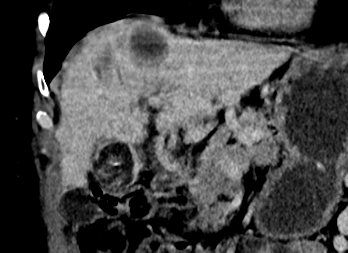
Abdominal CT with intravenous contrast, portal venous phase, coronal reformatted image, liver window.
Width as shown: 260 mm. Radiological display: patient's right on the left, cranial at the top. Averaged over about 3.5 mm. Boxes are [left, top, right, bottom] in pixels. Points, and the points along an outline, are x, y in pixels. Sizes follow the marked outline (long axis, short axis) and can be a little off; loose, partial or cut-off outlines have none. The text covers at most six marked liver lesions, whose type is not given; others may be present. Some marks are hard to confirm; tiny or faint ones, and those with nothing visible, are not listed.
FINDINGS: This plane shows four marked liver lesions. (1) 3.1 x 2.6 cm hypoattenuating, poorly enhancing lesion in the liver, within [130, 28, 166, 66]. (2) Rounded hypoattenuating focal lesion, 2.7 x 2.4 cm, in the right liver lobe, within [61, 188, 93, 221]. (3) 2.1 x 1.4 cm hypoattenuating lesion in the right lobe, within [95, 52, 113, 79]. (4) Hypoattenuating lesion, 0.6 cm, in the left liver lobe, within [211, 98, 218, 105]. Lesion 4 is too small to characterize. Lesion 1 measures about 45 HU against about 90 HU in the liver around it.
Conclusion: Four liver lesions in both lobes, the largest 3.1 cm on this plane. All are hypoattenuating to the liver.